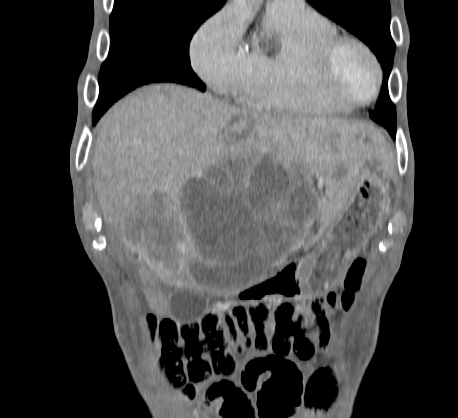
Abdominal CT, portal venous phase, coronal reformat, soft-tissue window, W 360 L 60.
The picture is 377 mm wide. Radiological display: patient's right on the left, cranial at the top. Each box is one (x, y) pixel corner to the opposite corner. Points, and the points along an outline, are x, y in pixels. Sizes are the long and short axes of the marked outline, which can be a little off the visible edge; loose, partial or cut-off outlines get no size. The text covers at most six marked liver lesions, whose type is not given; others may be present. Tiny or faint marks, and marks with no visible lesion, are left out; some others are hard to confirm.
There are five marked areas on this plane; they are parts of three liver lesions. (1a) 127 by 100 mm poorly enhancing, hypoattenuating part mostly in the left hepatic lobe, within (180, 153) to (317, 288). (1b) 69 by 47 mm hypoattenuating part mostly in the right hepatic lobe, within (123, 192) to (185, 271). (2) 30 by 21 mm hypoattenuating lesion in the left hepatic lobe, within (224, 114) to (252, 143). (3a) Hypoattenuating part, in the left liver lobe, at (329, 138). (3b) 14 by 10 mm oval hypoattenuating, poorly enhancing part in the left lobe, within (334, 163) to (346, 179). Part 1a's attenuation is about 35 HU; the adjacent liver is about 90 HU.